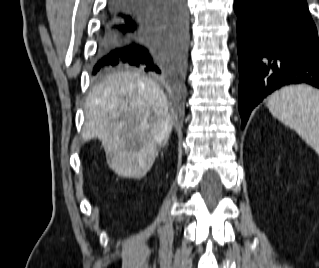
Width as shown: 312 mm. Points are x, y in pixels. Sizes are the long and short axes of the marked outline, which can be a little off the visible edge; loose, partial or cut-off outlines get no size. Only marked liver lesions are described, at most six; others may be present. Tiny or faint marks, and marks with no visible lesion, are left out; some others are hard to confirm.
CT abdomen, portal venous phase, coronal reconstruction, soft-tissue window, W 350 L 50.
{"findings": "A large lobulated hypoattenuating mass lesion is seen in the right hepatic lobe, subcapsular.", "appearance": "Its attenuation is about 75 HU; the adjacent liver is about 95 HU. It enhances unevenly, from about 40 to 110 HU. It could be a cluster of lesions or two adjacent lesions that have merged.", "position": "It lies at (133, 129).", "impression": "Large lobulated hypoattenuating mass lesion in the right hepatic lobe."}